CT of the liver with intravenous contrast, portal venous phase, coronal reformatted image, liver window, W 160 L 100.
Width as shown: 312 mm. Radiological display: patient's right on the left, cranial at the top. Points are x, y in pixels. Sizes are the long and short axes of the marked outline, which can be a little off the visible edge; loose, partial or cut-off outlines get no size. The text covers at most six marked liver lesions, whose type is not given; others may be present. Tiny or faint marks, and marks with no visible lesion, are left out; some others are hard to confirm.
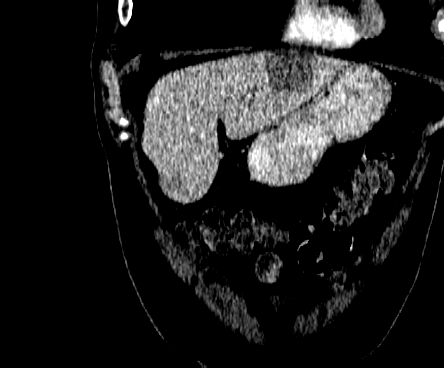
Description: This plane shows two marked liver lesions. (1) Round hypoattenuating mass lesion, 39 x 35 mm, in the left hepatic lobe, at (291, 71). (2) Hypoattenuating focal lesion in the liver, at (173, 182). Only its margin lies in this plane. Lesion 1's attenuation is about 70 HU; the adjacent liver is about 110 HU.
Impression: Multiple liver lesions, up to 3.9 cm here.